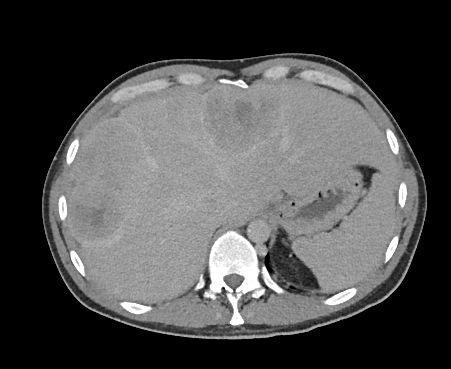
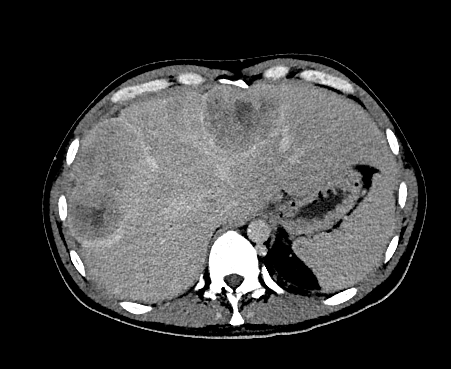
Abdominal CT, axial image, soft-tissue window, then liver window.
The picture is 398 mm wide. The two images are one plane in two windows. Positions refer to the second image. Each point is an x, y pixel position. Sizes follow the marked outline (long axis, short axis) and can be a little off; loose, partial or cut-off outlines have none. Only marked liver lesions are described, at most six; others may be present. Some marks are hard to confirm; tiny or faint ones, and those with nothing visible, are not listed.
- Findings: At least two marked liver lesions are seen on this slice. (1) Large heterogeneous mass, in the right hepatic lobe, at (116, 178). (2) Hypoattenuating mass lesion, 66 x 57 mm, in the left lobe, at (236, 119).
- Impression: Multiple liver lesions in both lobes.